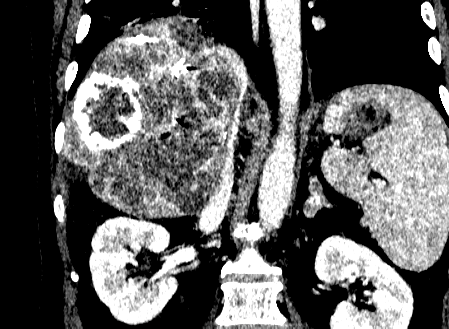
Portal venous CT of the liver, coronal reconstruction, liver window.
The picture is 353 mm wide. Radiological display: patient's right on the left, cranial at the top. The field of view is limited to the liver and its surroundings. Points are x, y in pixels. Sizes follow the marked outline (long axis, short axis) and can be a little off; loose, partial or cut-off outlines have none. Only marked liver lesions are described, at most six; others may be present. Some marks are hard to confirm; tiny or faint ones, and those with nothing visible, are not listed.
Description: There is a large heterogeneous lesion mainly in the right lobe, subcapsular. A markedly hyperattenuating focus of over 500 HU lies within it. Position: (143, 132).
Conclusion: Large heterogeneous lesion mainly in the right lobe.